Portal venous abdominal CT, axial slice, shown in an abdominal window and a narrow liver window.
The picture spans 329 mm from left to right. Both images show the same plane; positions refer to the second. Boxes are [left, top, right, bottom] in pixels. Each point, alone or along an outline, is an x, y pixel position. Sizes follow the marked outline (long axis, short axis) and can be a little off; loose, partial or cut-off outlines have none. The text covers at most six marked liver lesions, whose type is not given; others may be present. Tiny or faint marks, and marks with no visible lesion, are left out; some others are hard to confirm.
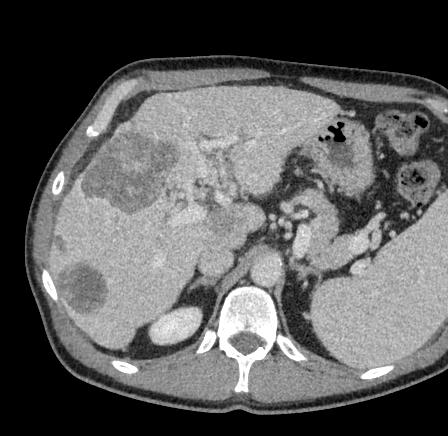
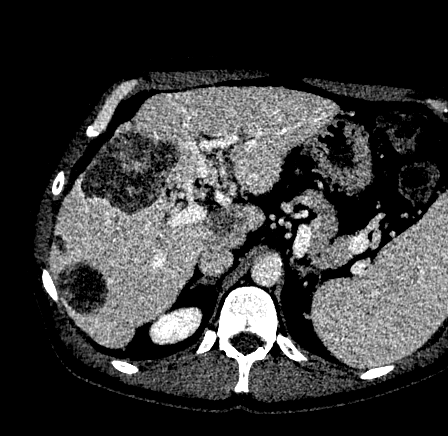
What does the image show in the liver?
There are four marked areas on this slice; they are parts of three liver lesions. (1a) 76 x 57 mm ovoid poorly enhancing, hypoattenuating part mostly in the right hepatic lobe, within [81, 128, 177, 213]. (2) Poorly enhancing, hypoattenuating lesion, 40 x 34 mm, in the right lobe, posteriorly, within [57, 263, 106, 313]. (1b) 26 x 21 mm hypoattenuating part in the liver, within [210, 210, 244, 237]. (3) Poorly enhancing, hypoattenuating lesion, 12 x 6 mm, in the right hepatic lobe, within [55, 236, 65, 251].
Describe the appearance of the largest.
Part 1a measures about 55 HU against about 115 HU in the liver around it. It is well defined.